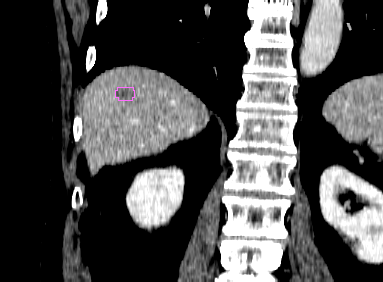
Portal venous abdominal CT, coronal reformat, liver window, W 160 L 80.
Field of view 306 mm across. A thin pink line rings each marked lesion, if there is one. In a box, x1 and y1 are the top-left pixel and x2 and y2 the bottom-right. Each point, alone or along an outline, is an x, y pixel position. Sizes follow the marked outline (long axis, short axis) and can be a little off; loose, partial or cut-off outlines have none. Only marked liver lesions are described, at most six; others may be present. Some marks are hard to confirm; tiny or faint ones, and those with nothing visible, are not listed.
This plane shows a hypoattenuating lesion in the right lobe, about 1.4 x 1.0 cm. Its attenuation is about 70 HU; the adjacent liver is about 95 HU.